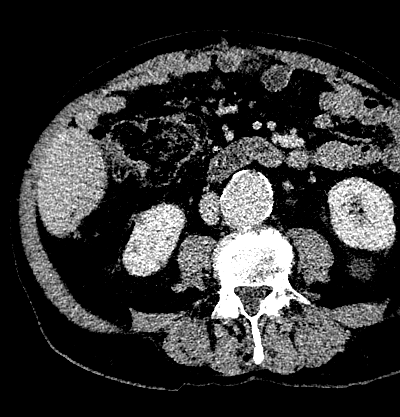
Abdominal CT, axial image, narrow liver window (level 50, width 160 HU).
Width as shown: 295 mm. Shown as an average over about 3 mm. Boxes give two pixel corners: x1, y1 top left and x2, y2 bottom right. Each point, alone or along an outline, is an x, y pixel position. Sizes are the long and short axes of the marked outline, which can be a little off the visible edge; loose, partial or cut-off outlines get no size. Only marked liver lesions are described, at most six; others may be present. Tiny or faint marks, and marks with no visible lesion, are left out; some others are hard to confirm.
{"findings": "This slice shows a hypoattenuating focal lesion in the right hepatic lobe, about 0.4 cm. At this size it is too small to characterize.", "position": "It lies within x1=70 y1=213 x2=75 y2=217.", "impression": "Hypoattenuating focal lesion, 4 mm, in the right hepatic lobe."}